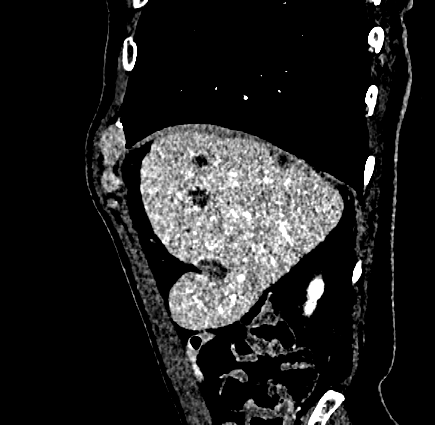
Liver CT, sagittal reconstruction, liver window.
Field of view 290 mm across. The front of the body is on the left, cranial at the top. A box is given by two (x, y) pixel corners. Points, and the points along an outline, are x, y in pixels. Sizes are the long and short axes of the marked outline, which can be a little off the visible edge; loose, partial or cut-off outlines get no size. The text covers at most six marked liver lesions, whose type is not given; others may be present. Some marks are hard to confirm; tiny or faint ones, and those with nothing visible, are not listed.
FINDINGS: Four marked liver lesions are seen on this plane. (1) 19 by 13 mm ovoid hypoattenuating focal lesion in the right hepatic lobe, outline (204, 260) (218, 261) (225, 269) (224, 277) (220, 280) (211, 280) (207, 277) (204, 274) (200, 263). (2) 15 by 12 mm hypoattenuating lesion in the right hepatic lobe, outline (193, 188) (205, 189) (208, 192) (209, 199) (205, 205) (199, 206) (192, 202) (189, 196) (189, 191). (3) Hypoattenuating focal lesion, 9 mm, in the right hepatic lobe, outline (200, 155) (205, 156) (206, 158) (207, 161) (204, 166) (197, 166) (194, 161) (195, 158). (4) Hypoattenuating focal lesion, in the right liver lobe, toward the back, abutting the liver capsule, at (282, 160). Only its margin lies in this plane. Lesion 1 is hypoattenuating to the liver parenchyma by about 65 HU (65 versus 130 HU). It is well circumscribed.
Summary: Four liver lesions in the right lobe, the largest 1.9 cm on this plane. All are hypoattenuating to the liver.